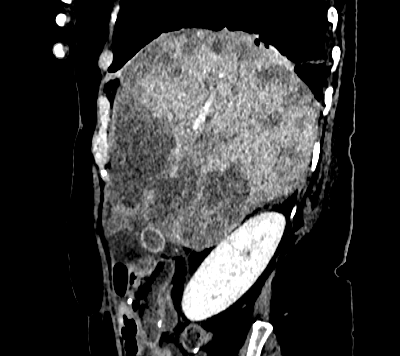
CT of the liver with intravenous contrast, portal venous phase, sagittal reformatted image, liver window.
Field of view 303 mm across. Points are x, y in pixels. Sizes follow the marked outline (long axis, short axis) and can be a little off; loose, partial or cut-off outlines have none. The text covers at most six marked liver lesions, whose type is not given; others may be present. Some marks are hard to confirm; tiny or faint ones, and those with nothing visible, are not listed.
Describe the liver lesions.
There are at least five marked areas on this plane; they are parts of at least three liver lesions. (1a) Large hypoattenuating, poorly enhancing part, mainly in the right lobe, at (210, 200). (1b) Lobulated slightly hypoattenuating part, in the right liver lobe, toward the back, at (273, 81). (1c) 17 x 14 mm hypoattenuating part in the right hepatic lobe, at (243, 50). (2) Round hypoattenuating lesion, 14 x 13 mm, in the right lobe, at (218, 45). (3) Faintly hypoattenuating focal lesion in the right liver lobe, toward the back, at (285, 154).
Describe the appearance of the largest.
Part 1a measures about 45 HU against about 75 HU in the liver around it. It may consist of adjoining lesions.